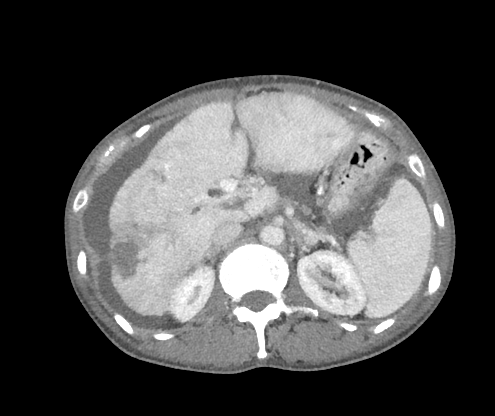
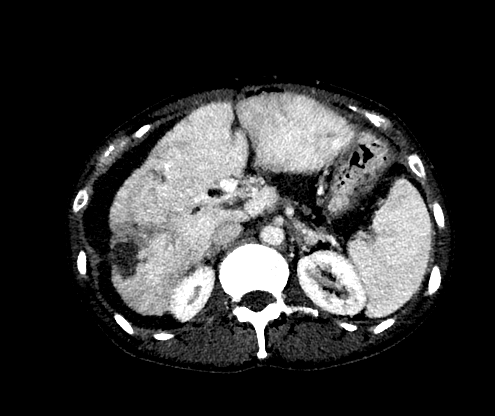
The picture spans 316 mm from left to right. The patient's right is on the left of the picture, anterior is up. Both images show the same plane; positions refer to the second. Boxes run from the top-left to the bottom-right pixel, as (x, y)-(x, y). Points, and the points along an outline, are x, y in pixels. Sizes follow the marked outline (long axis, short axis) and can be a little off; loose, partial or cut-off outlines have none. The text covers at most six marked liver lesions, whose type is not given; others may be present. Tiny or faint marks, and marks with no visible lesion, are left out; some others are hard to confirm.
Portal venous abdominal CT, transverse slice, shown in an abdominal window and a narrow liver window.
FINDINGS: A hypoattenuating mass lesion is seen in the right lobe. It measures about 65 HU against about 155 HU in the liver around it. It shows heterogeneous contrast enhancement, from about 45 to 120 HU. Location on the image: (124, 256).
IMPRESSION: Hypoattenuating mass lesion in the right lobe on this slice.